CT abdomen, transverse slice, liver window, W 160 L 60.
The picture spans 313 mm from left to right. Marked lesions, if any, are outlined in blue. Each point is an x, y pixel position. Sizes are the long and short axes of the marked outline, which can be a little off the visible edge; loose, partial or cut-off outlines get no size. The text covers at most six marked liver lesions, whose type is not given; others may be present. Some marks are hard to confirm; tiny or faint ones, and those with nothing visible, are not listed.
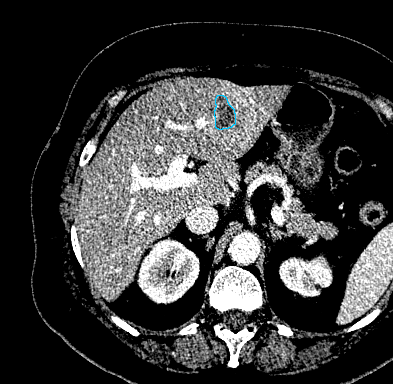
- Findings: Ovoid hypoattenuating lesion in the left lobe, about 26 x 16 mm.
- Appearance: It measures about 35 HU against about 75 HU in the liver around it.
- Impression: Ovoid hypoattenuating lesion, 2.6 cm, in the left lobe.